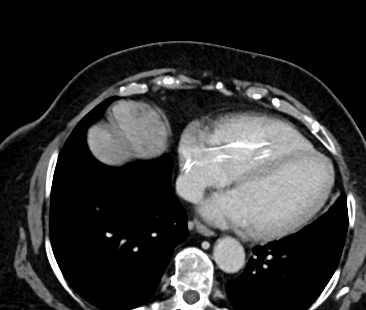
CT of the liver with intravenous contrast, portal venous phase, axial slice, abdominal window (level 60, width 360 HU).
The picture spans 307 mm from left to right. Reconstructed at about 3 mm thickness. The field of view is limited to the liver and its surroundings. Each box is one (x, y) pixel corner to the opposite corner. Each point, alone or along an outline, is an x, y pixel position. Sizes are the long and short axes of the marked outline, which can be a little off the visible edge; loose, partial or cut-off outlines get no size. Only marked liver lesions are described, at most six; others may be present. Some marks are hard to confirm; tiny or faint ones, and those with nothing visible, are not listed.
This slice shows a hypoattenuating mass lesion in the liver. This slice passes near its upper end. It measures about 70 HU against about 90 HU in the liver around it. Location on the image: (140, 113).